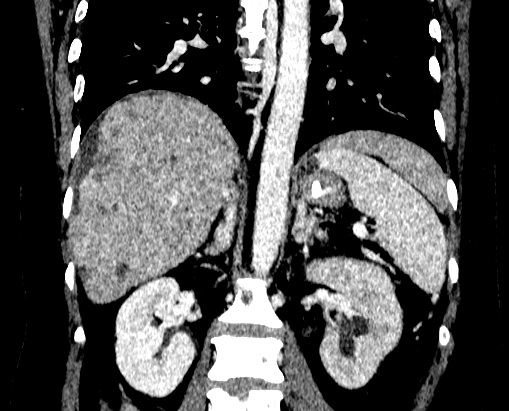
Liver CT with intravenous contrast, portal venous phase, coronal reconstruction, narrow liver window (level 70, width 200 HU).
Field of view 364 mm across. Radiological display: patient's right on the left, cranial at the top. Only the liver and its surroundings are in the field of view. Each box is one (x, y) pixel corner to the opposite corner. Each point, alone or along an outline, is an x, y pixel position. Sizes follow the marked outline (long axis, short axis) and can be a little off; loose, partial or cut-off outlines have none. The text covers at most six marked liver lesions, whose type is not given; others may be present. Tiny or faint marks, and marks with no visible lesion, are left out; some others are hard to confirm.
FINDINGS: Two marked liver lesions are seen on this plane. (1) 13 by 10 mm hypoattenuating focal lesion in the right hepatic lobe, outline 118,263 125,263 128,266 127,275 122,280 118,279 115,275 115,267. (2) Hypoattenuating lesion in the right hepatic lobe, at (104, 160). Lesion 1's attenuation is about 35 HU; the adjacent liver is about 90 HU. It is well circumscribed.
IMPRESSION: Two liver lesions in the right lobe on this plane.